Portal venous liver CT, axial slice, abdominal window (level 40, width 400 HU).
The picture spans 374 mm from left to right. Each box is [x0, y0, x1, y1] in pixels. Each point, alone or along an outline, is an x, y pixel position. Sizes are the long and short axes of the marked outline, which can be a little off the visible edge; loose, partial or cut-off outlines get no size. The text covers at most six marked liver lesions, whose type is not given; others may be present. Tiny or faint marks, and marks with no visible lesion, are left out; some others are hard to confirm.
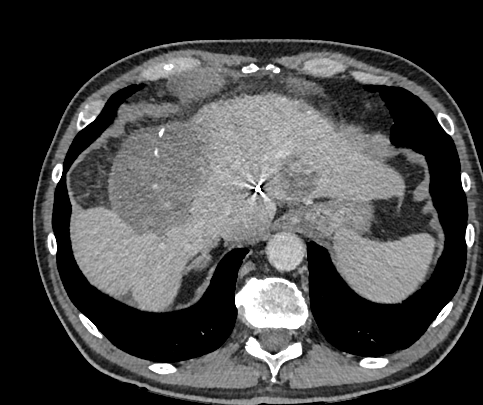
FINDINGS: This slice shows at least three marked liver lesions. (1) Ovoid hypoattenuating, poorly enhancing lesion, 9.5 x 7.0 cm, mostly in the right hepatic lobe, subcapsular, outline 177,124 195,126 198,131 199,161 204,179 194,194 190,209 191,217 184,223 171,227 162,235 151,232 138,234 120,218 114,209 110,193 111,174 120,162 127,143 135,134 143,130 150,130 162,135. (2) Rounded hypoattenuating mass, 3.5 x 3.0 cm, in the left liver lobe, outline 291,154 297,154 303,162 310,166 319,175 316,181 315,188 306,196 288,195 280,181 279,170 282,161. (3) Hypoattenuating focal lesion in the left lobe, at (301, 108). It is larger on the slices below. Lesion 1 is hypoattenuating to the liver parenchyma by about 50 HU (40 versus 90 HU).
Conclusion: Multiple liver lesions in both lobes, up to 9.5 cm here. All are hypoattenuating to the liver.